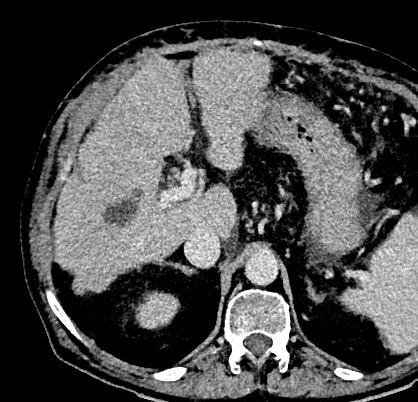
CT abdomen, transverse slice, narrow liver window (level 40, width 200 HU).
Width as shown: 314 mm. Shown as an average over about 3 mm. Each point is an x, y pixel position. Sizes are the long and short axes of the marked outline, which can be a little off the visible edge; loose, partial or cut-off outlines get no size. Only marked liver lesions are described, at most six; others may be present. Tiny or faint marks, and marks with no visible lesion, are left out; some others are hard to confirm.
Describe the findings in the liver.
This slice shows a hypoattenuating lesion in the right liver lobe. It is larger on the slices above.
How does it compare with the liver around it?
Its attenuation is about 15 HU; the adjacent liver is about 70 HU.
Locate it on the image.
Position: (121, 213).